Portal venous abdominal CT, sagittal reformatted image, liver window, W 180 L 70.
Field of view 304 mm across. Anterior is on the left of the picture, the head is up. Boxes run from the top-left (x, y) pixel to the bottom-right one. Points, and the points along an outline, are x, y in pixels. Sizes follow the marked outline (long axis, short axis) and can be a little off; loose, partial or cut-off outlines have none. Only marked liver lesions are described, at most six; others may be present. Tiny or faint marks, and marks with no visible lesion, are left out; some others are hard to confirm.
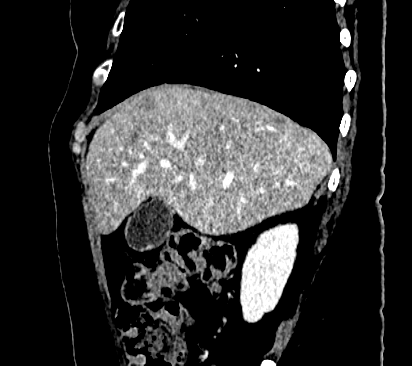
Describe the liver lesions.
This plane shows two marked liver lesions. (1) 12 by 10 mm rounded hypoattenuating lesion in the right hepatic lobe, anteriorly, within (141, 96) to (153, 110). (2) 6 by 4 mm hypoattenuating lesion in the right liver lobe, anteriorly, within (131, 134) to (136, 140). At this size, lesion 2 is too small to characterize.
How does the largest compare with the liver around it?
Lesion 1 measures about 70 HU against about 90 HU in the liver around it.